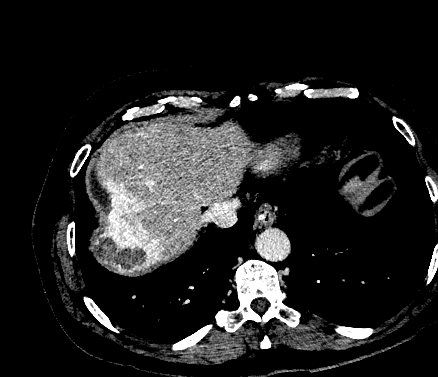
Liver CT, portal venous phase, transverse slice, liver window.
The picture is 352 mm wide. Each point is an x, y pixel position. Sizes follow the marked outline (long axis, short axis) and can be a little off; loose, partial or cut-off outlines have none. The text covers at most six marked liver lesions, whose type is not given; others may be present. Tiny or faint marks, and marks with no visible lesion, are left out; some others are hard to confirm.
Description: Hypoattenuating lesion in the right liver lobe, toward the back, about 44 by 19 mm. Its attenuation is about 65 HU; the adjacent liver is about 105 HU.
Conclusion: Hypoattenuating lesion, 4.4 cm, in the right liver lobe.